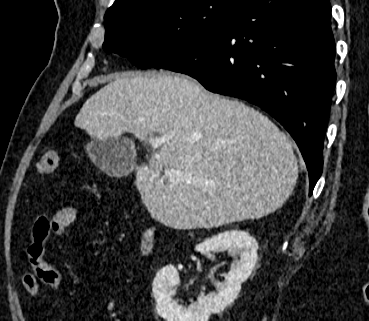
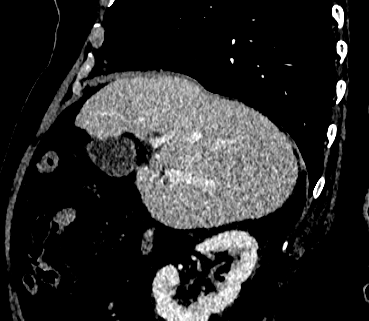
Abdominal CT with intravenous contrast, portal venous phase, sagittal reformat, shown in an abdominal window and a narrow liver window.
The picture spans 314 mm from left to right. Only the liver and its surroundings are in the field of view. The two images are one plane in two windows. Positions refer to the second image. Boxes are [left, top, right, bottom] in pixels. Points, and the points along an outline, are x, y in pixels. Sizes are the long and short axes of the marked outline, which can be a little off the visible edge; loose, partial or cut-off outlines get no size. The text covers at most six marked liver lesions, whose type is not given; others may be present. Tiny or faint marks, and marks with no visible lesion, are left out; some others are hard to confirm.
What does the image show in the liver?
No liver lesion is outlined on this plane. Liver attenuation is about 95 HU.